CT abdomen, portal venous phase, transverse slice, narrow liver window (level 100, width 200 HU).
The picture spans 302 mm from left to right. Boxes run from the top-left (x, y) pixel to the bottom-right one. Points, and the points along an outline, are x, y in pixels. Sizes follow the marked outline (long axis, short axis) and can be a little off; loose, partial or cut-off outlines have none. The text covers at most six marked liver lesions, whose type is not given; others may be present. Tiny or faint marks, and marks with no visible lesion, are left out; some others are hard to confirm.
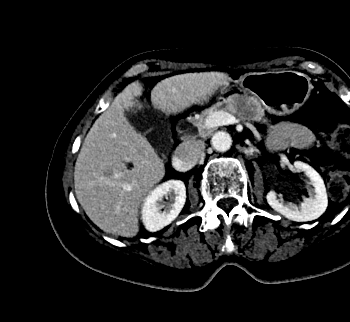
- Findings: Two focal liver lesions are marked on this slice. (1) 8 mm hypoattenuating lesion in the right liver lobe, outline 107,169 111,170 112,172 110,176 106,176 104,174 104,171. (2) Hypoattenuating lesion, 7 mm, in the right liver lobe, within (126, 162) to (133, 169). Lesion 2 is too small to characterize.
- Impression: Two liver lesions in the right lobe, the largest 8 mm on this slice.